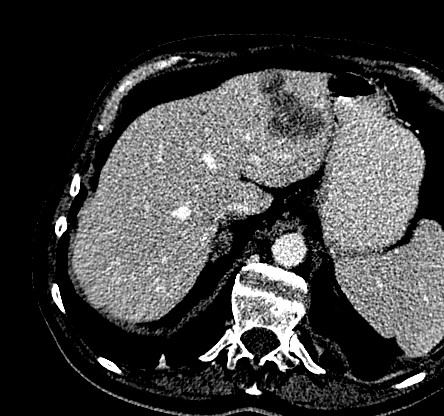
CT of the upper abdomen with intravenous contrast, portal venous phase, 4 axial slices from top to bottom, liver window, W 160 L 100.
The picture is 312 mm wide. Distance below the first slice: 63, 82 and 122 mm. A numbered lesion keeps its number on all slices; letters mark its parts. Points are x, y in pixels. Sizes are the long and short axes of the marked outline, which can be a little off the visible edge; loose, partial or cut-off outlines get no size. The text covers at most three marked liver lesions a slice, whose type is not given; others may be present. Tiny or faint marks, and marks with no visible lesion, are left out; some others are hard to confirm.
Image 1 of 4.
(1) Lobulated hypoattenuating mass lesion in the left hepatic lobe, about 58 x 34 mm overall. It is hypoattenuating to the liver parenchyma by about 45 HU (70 versus 115 HU). Its outline is notched, as when neighboring lesions touch.
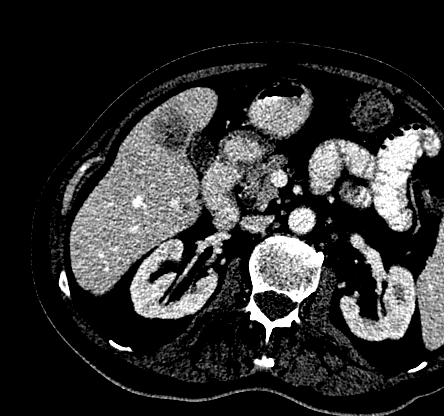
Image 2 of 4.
Two focal liver lesions are marked on this slice. (2) 31 x 27 mm hypoattenuating lesion in the liver, at (170, 129). (3) 4 mm hypoattenuating lesion in the right hepatic lobe, at (186, 207). At this size, lesion 3 is too small to characterize. Lesion 2 measures about 75 HU against about 115 HU in the liver around it.
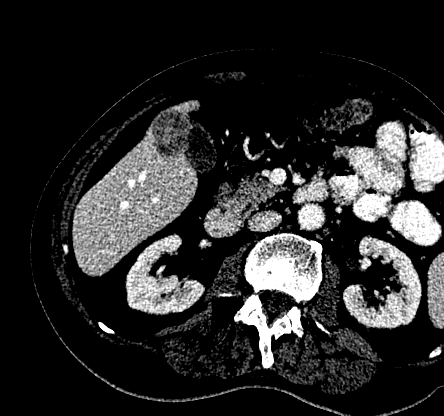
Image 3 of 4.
(2) Hypoattenuating mass in the liver, abutting the liver capsule, about 32 x 26 mm. It is hypoattenuating to the liver parenchyma by about 50 HU (65 versus 115 HU).
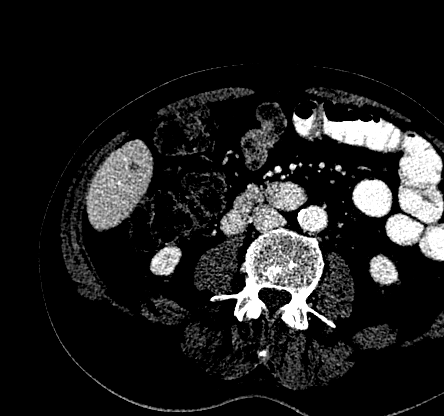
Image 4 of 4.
(4) Hypoattenuating lesion in the right liver lobe, about 6 mm. It is too small to characterize. Location on the image: (133, 166).
Impression: Four marked liver lesions are seen on these slices in both lobes. The largest is 5.0 x 5.4 x 4.8 cm in extent (transverse x anteroposterior x craniocaudal), about 39 mL.